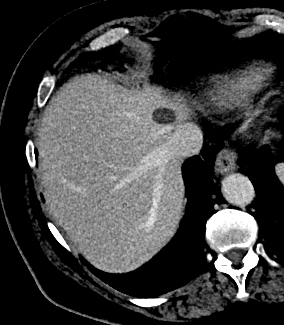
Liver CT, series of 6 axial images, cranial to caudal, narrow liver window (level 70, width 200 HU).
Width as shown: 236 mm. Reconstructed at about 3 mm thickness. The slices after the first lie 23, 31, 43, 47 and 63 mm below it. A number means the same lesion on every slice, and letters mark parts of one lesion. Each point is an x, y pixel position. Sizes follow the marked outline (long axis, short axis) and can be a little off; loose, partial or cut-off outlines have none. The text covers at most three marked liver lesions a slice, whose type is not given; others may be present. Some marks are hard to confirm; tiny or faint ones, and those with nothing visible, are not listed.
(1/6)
(1) This slice shows a hypoattenuating lesion in the liver, about 2.0 x 1.3 cm. Its attenuation is about 20 HU; the adjacent liver is about 85 HU. It is well circumscribed.
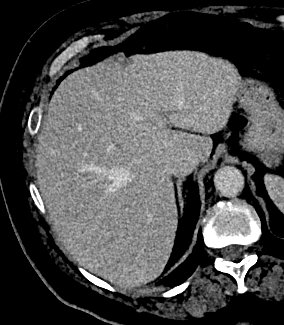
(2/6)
(2) There is a hypoattenuating lesion in the liver. This slice passes near its upper end. Its attenuation is about 55 HU; the adjacent liver is about 80 HU. It lies at (115, 60).
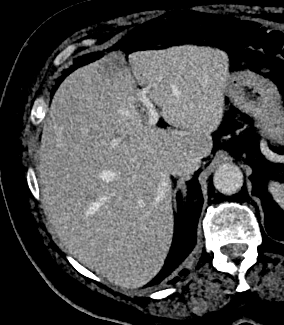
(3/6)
(2) This slice shows a hypoattenuating lesion mostly in the right hepatic lobe, subcapsular, about 2.1 x 1.8 cm. It is hypoattenuating to the liver parenchyma by about 20 HU (55 versus 75 HU). It lies at (114, 63).
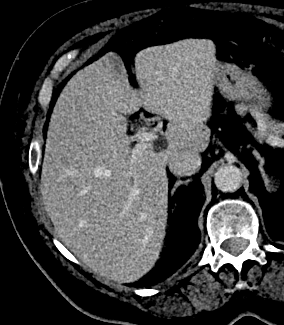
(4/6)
This slice shows two marked liver lesions. (2) 1.8 x 1.1 cm ovoid hypoattenuating lesion in the right liver lobe, anteriorly, abutting the liver capsule, at (114, 62). (3) Hypoattenuating focal lesion, 1.4 x 1.1 cm, in the liver, at (160, 144). Lesion 2 measures about 50 HU against about 75 HU in the liver around it.
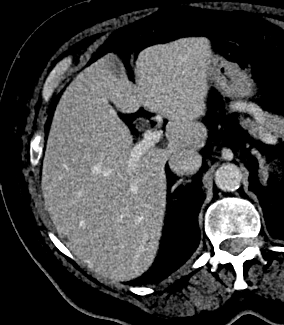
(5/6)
This slice shows three marked liver lesions. (2) Oval hypoattenuating lesion, 1.9 x 1.1 cm, in the right liver lobe, anteriorly, subcapsular, at (114, 64). (3) Ovoid hypoattenuating lesion, 1.0 x 0.8 cm, in the liver, at (162, 144). (4) Hypoattenuating lesion, 0.6 cm, in the right liver lobe, posteriorly, at (65, 238). At this size, lesion 4 is too small to characterize. Lesion 2 measures about 45 HU against about 80 HU in the liver around it.
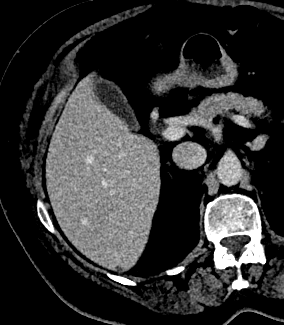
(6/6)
(5) This slice shows a hypoattenuating lesion in the right lobe, posteriorly, about 0.6 cm. It is too small to characterize. It lies at (118, 268).
Conclusion: Five liver lesions are marked in the scan.